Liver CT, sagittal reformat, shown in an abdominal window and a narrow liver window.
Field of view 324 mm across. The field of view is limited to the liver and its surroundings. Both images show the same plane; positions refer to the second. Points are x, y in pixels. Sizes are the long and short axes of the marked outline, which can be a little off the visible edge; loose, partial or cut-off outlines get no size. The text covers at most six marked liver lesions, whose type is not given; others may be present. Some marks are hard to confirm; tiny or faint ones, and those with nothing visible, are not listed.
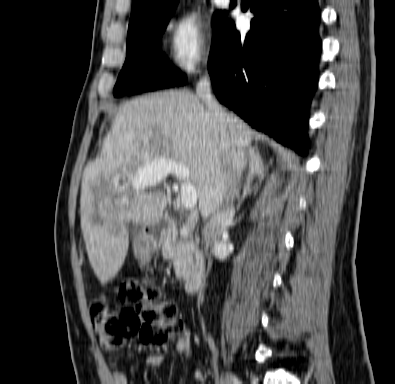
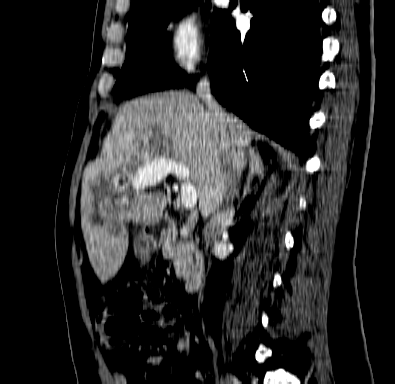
Two focal liver lesions are marked on this plane. (1) Lobulated hypoattenuating lesion in the left hepatic lobe, at (112, 206). (2) Hypoattenuating lesion in the liver, at (159, 143). This plane passes near its edge. Lesion 1 measures about 70 HU against about 100 HU in the liver around it. It could be a cluster of lesions or two adjacent lesions that have merged.